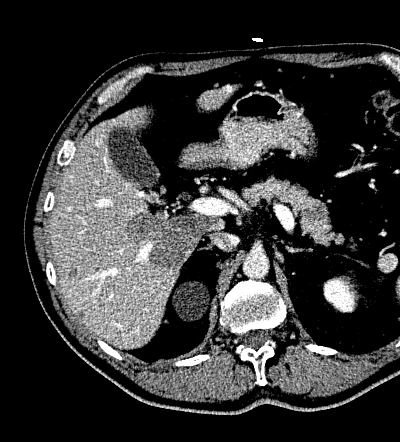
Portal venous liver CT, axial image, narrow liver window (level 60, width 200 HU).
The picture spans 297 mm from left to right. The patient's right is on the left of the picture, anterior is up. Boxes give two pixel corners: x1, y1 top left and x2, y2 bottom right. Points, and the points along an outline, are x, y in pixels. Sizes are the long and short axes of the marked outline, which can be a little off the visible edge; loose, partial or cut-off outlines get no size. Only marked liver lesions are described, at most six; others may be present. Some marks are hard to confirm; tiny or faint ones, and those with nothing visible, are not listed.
Findings: This slice shows at least two marked liver lesions. (1) Hypoattenuating mass lesion, mostly in the right hepatic lobe, subcapsular, at (170, 241). (2) Hypoattenuating focal lesion in the right liver lobe, posteriorly, at (81, 314). Lesion 1 is hypoattenuating to the liver parenchyma by about 30 HU (55 versus 85 HU).
IMPRESSION: Multiple liver lesions in the right lobe.